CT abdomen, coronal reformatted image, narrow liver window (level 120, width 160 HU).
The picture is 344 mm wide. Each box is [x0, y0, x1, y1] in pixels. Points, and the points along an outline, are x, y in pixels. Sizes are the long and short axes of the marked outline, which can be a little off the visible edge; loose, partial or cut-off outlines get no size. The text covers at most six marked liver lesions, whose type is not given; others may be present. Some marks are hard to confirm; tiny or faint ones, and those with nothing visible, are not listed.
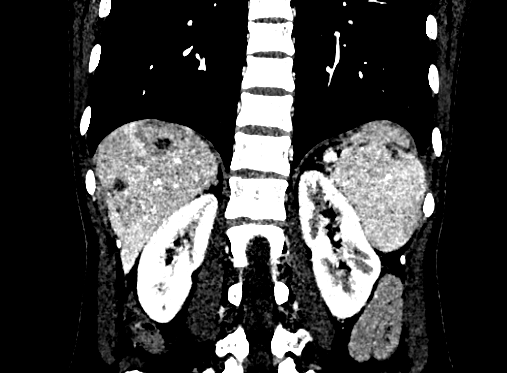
Three marked liver lesions are seen on this plane. (1) Hypoattenuating mass in the right hepatic lobe, subcapsular, at (162, 135). (2) Mildly hypoattenuating focal lesion in the right lobe, at (128, 213). (3) 10 by 8 mm round hypoattenuating focal lesion in the right hepatic lobe, outline 116,179 122,179 126,183 126,187 122,190 116,190 113,186 113,183. Lesion 1 measures about 130 HU against about 150 HU in the liver around it. Its attenuation is heterogeneous, from about 50 to 155 HU.